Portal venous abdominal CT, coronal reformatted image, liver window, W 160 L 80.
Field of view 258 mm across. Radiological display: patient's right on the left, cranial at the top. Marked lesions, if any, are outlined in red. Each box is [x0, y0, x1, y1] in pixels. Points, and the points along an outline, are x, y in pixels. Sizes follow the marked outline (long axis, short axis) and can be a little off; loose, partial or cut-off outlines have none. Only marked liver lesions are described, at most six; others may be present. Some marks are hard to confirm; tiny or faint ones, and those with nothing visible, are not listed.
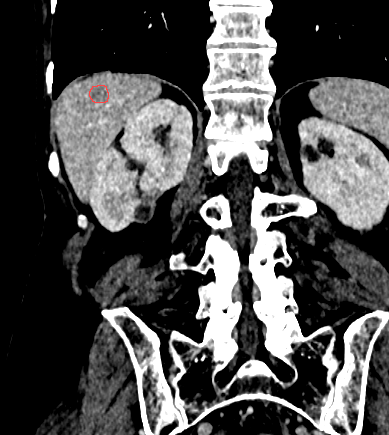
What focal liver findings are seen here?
Round hypoattenuating lesion in the right liver lobe, about 1.2 x 1.2 cm.
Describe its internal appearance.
Its attenuation is about 75 HU; the adjacent liver is about 95 HU.